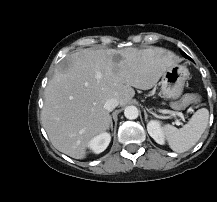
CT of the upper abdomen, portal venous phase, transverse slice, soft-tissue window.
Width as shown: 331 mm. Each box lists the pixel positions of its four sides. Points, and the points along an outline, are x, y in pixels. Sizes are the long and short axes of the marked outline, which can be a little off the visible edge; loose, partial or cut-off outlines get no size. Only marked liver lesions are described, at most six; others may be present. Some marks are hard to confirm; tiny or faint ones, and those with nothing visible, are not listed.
At least three marked liver lesions are seen on this slice. (1) Lesion mostly in the left hepatic lobe, at (120, 64). (2) Hypoattenuating mass lesion in the right lobe, anteriorly, at (65, 65). (3) Oval hypoattenuating lesion, 1.2 x 0.9 cm, in the left hepatic lobe, outline (164, 51) (166, 51) (167, 52) (167, 55) (166, 56) (161, 56) (160, 55) (161, 53).